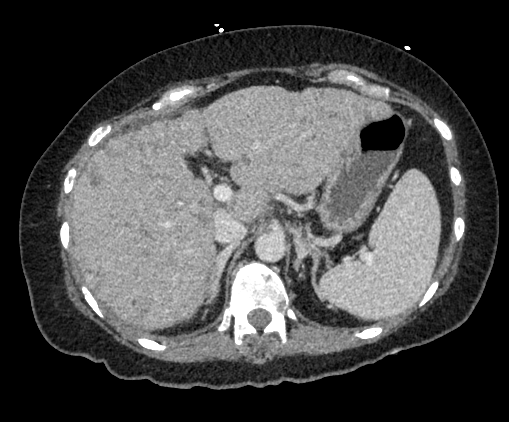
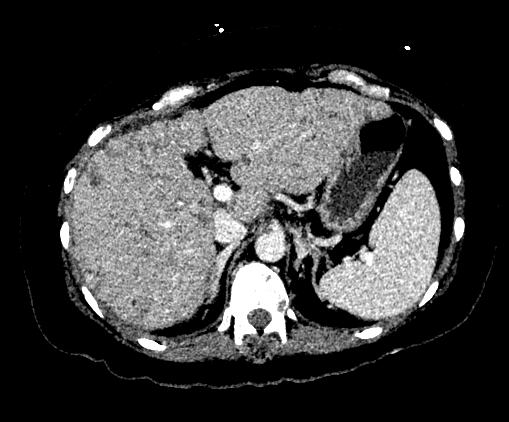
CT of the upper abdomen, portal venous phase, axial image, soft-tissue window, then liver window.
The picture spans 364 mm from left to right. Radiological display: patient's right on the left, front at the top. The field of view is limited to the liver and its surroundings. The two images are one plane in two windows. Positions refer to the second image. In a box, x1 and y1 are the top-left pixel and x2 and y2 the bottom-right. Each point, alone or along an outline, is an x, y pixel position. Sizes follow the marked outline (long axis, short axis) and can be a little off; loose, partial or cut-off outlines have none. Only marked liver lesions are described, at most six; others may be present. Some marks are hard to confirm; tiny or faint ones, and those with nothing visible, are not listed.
FINDINGS: An oval poorly enhancing, hypoattenuating lesion is seen in the right hepatic lobe; it measures about 1.1 x 0.8 cm on this slice. It is hypoattenuating to the liver parenchyma by about 45 HU (50 versus 95 HU). Location on the image: x1=89 y1=172 x2=100 y2=186.
Conclusion: Oval poorly enhancing, hypoattenuating lesion in the right hepatic lobe, 1.1 cm on this slice.